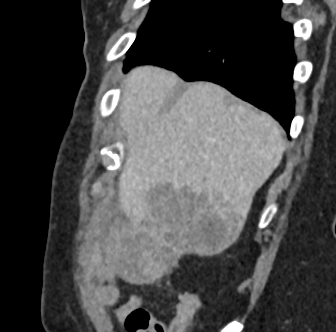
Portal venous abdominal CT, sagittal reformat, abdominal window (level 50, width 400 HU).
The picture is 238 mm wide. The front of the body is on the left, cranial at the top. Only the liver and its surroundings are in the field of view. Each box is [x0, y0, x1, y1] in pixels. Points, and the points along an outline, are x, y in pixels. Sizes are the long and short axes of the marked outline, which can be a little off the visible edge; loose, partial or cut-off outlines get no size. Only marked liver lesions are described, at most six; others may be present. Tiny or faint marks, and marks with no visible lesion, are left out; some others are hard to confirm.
On this image: This plane shows a lobulated hypoattenuating mass lesion in the right lobe, abutting the liver capsule, about 96 x 56 mm overall. Its attenuation is about 65 HU; the adjacent liver is about 110 HU. It could be a cluster of lesions or two adjacent lesions that have merged. Outline: 160,182 168,182 176,188 203,188 217,198 223,211 240,216 238,230 232,241 223,248 210,252 183,251 175,257 174,262 159,269 148,279 126,278 116,268 111,246 120,232 135,228 145,217 147,191.
Conclusion: Lobulated hypoattenuating mass lesion, 9.6 cm, in the right lobe.